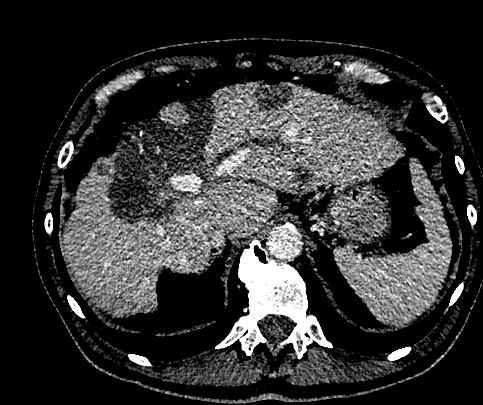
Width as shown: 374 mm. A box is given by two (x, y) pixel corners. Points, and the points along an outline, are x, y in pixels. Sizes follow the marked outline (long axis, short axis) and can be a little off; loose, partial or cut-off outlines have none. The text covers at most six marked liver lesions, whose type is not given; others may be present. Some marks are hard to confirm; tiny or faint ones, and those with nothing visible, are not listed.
CT abdomen, portal venous phase, transverse slice, liver window.
On this image: This slice shows three marked liver lesions. (1) Lobulated hypoattenuating, poorly enhancing mass lesion, 11.2 x 6.8 cm overall, mainly in the right lobe, within (95, 104)-(210, 221). (2) Oval hypoattenuating, poorly enhancing lesion, 2.9 x 2.2 cm, in the left hepatic lobe, subcapsular, within (255, 82)-(291, 109). (3) Rounded poorly enhancing, hypoattenuating lesion in the left hepatic lobe, at (302, 176). This slice passes near its lower end. Lesion 1 measures about 40 HU against about 90 HU in the liver around it. It may consist of adjoining lesions.
Conclusion: Multiple liver lesions in both lobes, up to 11.2 cm here. All are hypoattenuating to the liver.